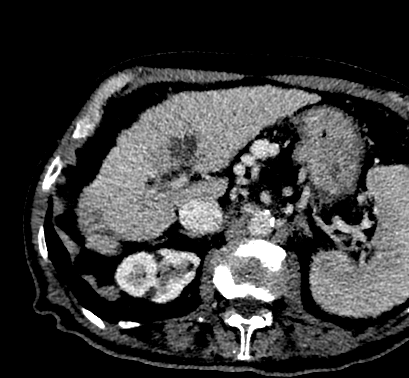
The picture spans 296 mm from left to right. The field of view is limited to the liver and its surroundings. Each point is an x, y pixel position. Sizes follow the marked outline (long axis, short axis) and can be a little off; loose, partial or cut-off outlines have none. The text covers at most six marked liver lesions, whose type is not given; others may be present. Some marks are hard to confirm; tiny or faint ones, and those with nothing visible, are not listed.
CT of the liver, portal venous phase, axial image, liver window, W 180 L 80.
{"findings": "Two marked liver lesions are seen on this slice. (1) 2.6 x 2.5 cm round hypoattenuating, poorly enhancing lesion in the liver, at (182, 151). (2) Hypoattenuating lesion in the right hepatic lobe, at (99, 214).", "appearance": "Lesion 1's attenuation is about 45 HU; the adjacent liver is about 95 HU.", "impression": "Multiple liver lesions, up to 2.6 cm here."}